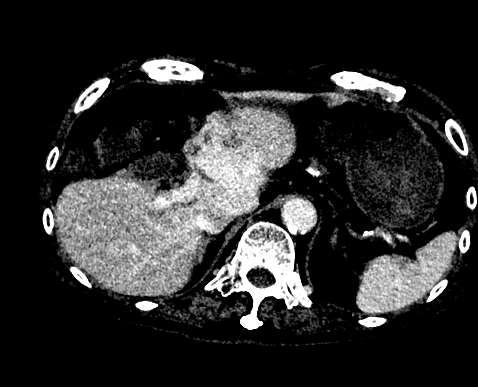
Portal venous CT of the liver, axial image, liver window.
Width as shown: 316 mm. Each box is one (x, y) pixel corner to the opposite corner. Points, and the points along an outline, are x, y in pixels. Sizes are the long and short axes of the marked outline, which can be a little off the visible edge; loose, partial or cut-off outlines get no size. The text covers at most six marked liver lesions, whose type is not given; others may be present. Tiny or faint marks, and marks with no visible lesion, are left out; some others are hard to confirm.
This slice shows a hyperattenuating lesion in the liver. It is hyperattenuating to the liver parenchyma by about 30 HU (160 versus 130 HU). It shows heterogeneous contrast enhancement, from about 110 to 180 HU. Position: (232, 182).